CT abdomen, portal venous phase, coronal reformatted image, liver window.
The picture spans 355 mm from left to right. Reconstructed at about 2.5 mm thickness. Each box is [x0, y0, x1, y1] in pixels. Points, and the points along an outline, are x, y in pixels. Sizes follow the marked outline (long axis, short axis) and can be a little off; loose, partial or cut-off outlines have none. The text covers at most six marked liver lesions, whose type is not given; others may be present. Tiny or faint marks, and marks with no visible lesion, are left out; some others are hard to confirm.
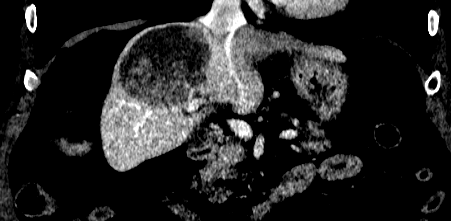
Hypoattenuating lesion in the liver, about 77 x 62 mm. It measures about 55 HU against about 130 HU in the liver around it. It enhances only in part, measuring from about 25 to 90 HU. It is well circumscribed. It lies within [118, 25, 209, 106].